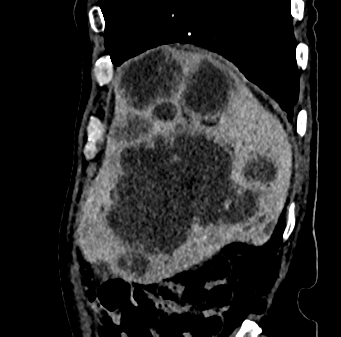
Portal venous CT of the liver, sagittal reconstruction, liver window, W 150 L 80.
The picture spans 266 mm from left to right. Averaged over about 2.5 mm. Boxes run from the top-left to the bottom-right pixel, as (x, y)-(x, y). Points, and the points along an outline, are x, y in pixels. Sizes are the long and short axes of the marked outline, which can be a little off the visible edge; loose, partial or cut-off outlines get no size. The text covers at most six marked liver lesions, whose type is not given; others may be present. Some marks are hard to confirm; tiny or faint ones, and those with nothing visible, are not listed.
On this image: This plane shows at least two marked liver lesions. (1) Large hypoattenuating lesion, in the right lobe, at (166, 183). (2) Hypoattenuating lesion, 8 mm, in the right hepatic lobe, posteriorly, subcapsular, outline (268, 223) (272, 224) (272, 228) (270, 231) (266, 232) (264, 231) (264, 227) (265, 224). At this size, lesion 2 is too small to characterize. Lesion 1's attenuation is about 30 HU; the adjacent liver is about 80 HU. It may consist of adjoining lesions.
IMPRESSION: Multiple liver lesions in the right lobe.